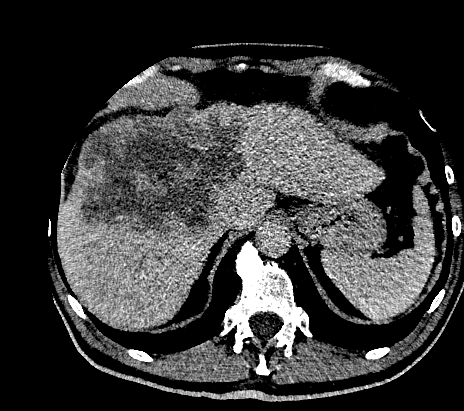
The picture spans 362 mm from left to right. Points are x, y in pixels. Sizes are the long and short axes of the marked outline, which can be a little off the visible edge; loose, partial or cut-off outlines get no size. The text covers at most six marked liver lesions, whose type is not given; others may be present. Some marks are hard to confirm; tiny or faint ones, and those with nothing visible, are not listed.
CT abdomen, transverse slice, liver window, W 150 L 70.
Description: There is a hypoattenuating lesion in the liver, measuring about 146 by 107 mm. It measures about 45 HU against about 80 HU in the liver around it.
Summary: Hypoattenuating lesion in the liver, up to 14.6 cm here.